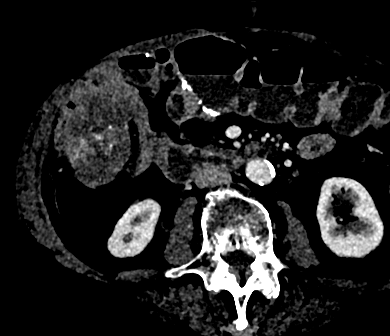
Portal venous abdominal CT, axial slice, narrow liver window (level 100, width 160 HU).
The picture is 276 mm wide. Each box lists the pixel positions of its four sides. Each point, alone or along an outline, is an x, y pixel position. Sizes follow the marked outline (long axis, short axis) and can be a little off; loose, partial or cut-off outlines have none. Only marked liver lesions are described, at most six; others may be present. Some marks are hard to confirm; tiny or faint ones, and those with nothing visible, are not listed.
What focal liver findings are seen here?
This slice shows a lesion in the right liver lobe, abutting the liver capsule, about 74 by 47 mm.
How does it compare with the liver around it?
It is partially enhancing, ranging from about 35 to 90 HU.
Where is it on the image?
Its edge follows (102, 82) (111, 82) (123, 86) (134, 97) (137, 106) (133, 117) (126, 124) (129, 154) (125, 162) (109, 180) (97, 184) (89, 184) (83, 181) (76, 173) (72, 158) (67, 149) (65, 131) (68, 122) (81, 109) (82, 102) (86, 94) (93, 87).